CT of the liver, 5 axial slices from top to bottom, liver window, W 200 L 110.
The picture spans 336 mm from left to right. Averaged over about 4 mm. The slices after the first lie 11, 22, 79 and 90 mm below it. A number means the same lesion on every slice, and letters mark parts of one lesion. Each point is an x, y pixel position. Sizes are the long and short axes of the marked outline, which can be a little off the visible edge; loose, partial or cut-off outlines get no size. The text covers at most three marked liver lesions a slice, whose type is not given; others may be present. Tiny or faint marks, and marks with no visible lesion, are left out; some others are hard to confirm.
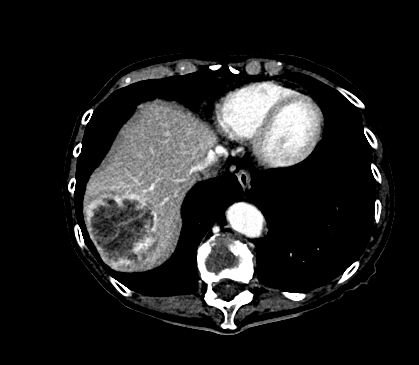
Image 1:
(1) There is a hypoattenuating lesion in the right liver lobe, subcapsular. It measures about 60 HU against about 130 HU in the liver around it. Its attenuation is heterogeneous, from about 35 to 100 HU. It lies at (118, 228).
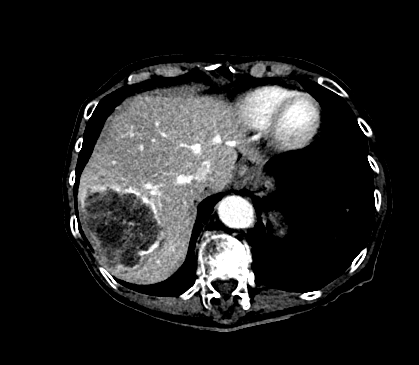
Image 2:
(1) There is a hypoattenuating lesion in the right lobe, measuring about 68 x 53 mm. Its attenuation is about 50 HU; the adjacent liver is about 130 HU.
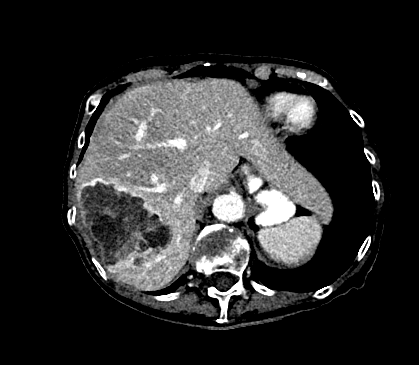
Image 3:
(1) This slice shows a hypoattenuating lesion in the right hepatic lobe, about 81 x 59 mm. Its attenuation is about 55 HU; the adjacent liver is about 135 HU. It is heterogeneous, ranging from about 25 to 105 HU.
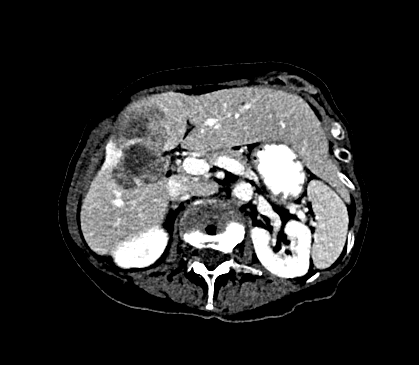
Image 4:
(2) This slice shows a hypoattenuating mass in the liver, about 71 x 41 mm. Its attenuation is about 85 HU; the adjacent liver is about 140 HU. Its attenuation is heterogeneous, from about 50 to 125 HU.
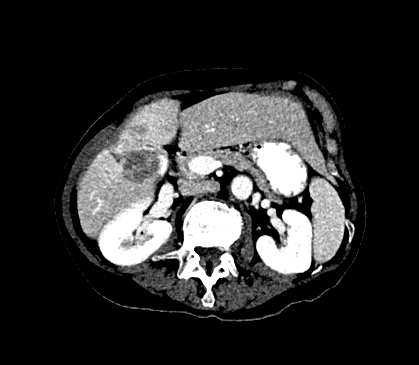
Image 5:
This slice shows two marked areas that join into one lesion outside it. (2a) Hypoattenuating part mainly in the right lobe, at (140, 165). This slice passes near its lower end. (2b) Hypoattenuating part, in the liver, at (139, 130). It is larger on the slices above. Part 2a measures about 95 HU against about 145 HU in the liver around it.
Conclusion: Two liver lesions are marked in the scan in the right lobe.